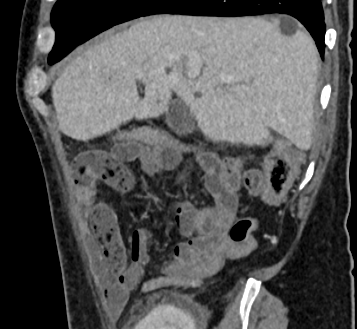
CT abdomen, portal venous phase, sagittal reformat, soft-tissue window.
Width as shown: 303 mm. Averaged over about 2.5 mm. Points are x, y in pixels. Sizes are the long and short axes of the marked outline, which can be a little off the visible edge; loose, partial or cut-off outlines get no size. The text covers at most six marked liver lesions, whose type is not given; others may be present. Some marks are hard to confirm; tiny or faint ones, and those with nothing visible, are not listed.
Three marked liver lesions are seen on this plane. (1) 1.8 x 1.7 cm hypoattenuating lesion in the right lobe, toward the back, abutting the liver capsule, at (288, 26). (2) 0.7 cm hypoattenuating focal lesion in the right lobe, at (168, 70). (3) 0.7 cm hypoattenuating focal lesion in the right hepatic lobe, at (197, 94). Lesion 3 is too small to characterize. Lesion 1 is hypoattenuating to the liver parenchyma by about 100 HU (10 versus 110 HU). It is well circumscribed.